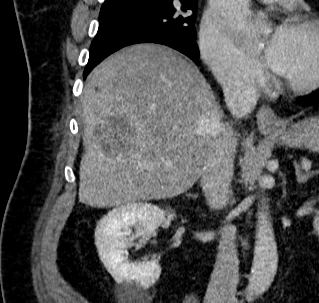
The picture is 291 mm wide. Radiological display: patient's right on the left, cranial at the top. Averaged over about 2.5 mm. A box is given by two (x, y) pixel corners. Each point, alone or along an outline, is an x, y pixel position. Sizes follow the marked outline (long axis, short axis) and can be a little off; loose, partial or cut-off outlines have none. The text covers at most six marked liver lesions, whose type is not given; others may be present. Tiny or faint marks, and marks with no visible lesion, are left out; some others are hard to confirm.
Liver CT, coronal reformat, abdominal window (level 60, width 360 HU).
- Findings: This plane shows two marked liver lesions. (1) Round hypoattenuating lesion, 42 by 38 mm, in the right lobe, outline (117, 114) (120, 115) (123, 114) (129, 118) (130, 123) (135, 128) (135, 134) (132, 139) (132, 144) (127, 151) (123, 152) (122, 154) (119, 154) (117, 156) (110, 157) (106, 156) (104, 154) (97, 143) (96, 137) (94, 135) (94, 129) (95, 126) (102, 123) (107, 116). (2) 6 mm hypoattenuating lesion in the right liver lobe, within (94, 87)-(99, 91). Lesion 2 is too small to characterize.
- Appearance: Lesion 1 is hypoattenuating to the liver parenchyma by about 35 HU (45 versus 80 HU).
- Impression: Two liver lesions in the right lobe, the largest 4.2 cm on this plane.